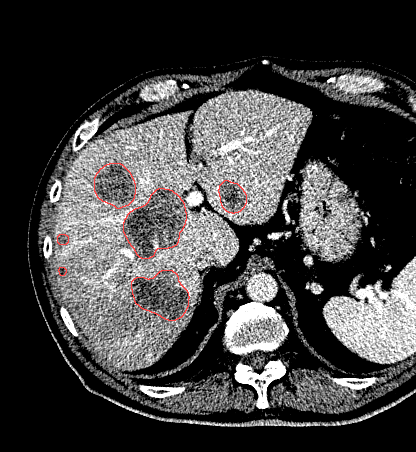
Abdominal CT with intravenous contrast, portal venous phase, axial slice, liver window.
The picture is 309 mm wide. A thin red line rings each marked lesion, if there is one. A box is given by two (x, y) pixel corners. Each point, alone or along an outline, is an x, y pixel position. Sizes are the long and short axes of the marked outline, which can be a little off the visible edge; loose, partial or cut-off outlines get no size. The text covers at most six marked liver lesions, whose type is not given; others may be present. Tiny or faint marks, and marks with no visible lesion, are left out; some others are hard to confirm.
This slice shows six marked areas, which belong to four liver lesions. (1a) Hypoattenuating, poorly enhancing part, 54 x 42 mm, mainly in the right lobe, at (157, 225). (1b) Poorly enhancing, hypoattenuating part, 45 x 33 mm, in the right hepatic lobe, posteriorly, at (164, 295). (1c) 33 x 29 mm round poorly enhancing, hypoattenuating part in the right liver lobe, at (113, 184). (2) 24 x 19 mm ovoid poorly enhancing, hypoattenuating lesion in the left lobe, at (233, 199). (3) Hypoattenuating lesion, 8 mm, in the right hepatic lobe, at (62, 239). (4) Hypoattenuating lesion, 5 mm, in the right lobe, at (62, 271). Lesions 3 and 4 are too small to characterize. Part 1a is hypoattenuating to the liver parenchyma by about 45 HU (50 versus 95 HU).